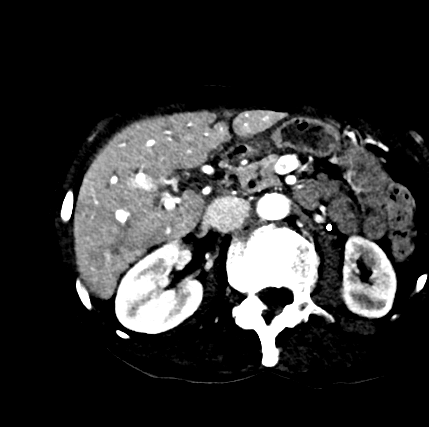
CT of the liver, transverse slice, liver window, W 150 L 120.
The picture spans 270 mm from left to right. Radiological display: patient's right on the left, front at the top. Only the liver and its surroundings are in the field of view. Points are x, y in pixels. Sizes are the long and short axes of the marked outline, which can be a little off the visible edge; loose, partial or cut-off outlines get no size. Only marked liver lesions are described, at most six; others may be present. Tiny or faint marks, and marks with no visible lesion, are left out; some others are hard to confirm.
Description: There is a hypoattenuating lesion in the right lobe, measuring about 0.6 cm. Position: (114, 250).
Impression: Hypoattenuating lesion in the right lobe, 6 mm on this slice.